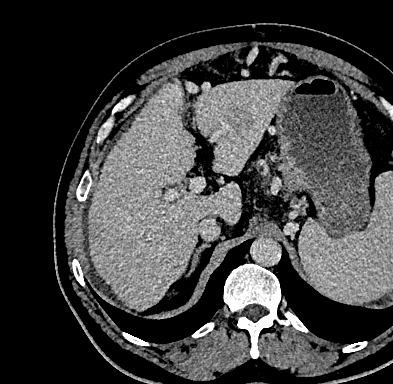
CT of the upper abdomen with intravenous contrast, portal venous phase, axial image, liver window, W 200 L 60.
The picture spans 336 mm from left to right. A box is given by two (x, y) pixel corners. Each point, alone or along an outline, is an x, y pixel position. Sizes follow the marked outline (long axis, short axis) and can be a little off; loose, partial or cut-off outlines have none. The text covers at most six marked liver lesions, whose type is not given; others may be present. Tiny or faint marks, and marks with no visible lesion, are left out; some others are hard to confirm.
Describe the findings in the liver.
Slightly hypoattenuating focal lesion in the left liver lobe. This slice passes near its lower end.
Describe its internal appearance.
Its attenuation is about 65 HU; the adjacent liver is about 80 HU.
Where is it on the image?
It lies at (241, 123).